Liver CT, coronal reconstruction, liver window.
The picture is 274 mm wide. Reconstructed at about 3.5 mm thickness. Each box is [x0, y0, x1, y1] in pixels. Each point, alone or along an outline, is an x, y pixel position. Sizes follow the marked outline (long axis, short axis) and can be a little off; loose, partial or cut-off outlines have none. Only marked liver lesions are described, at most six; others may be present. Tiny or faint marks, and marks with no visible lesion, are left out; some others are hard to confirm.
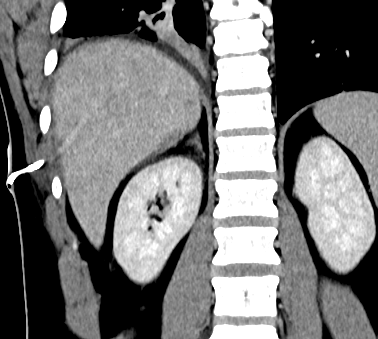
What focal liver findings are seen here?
Hypoattenuating focal lesion in the right lobe, abutting the liver capsule.
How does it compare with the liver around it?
It is hypoattenuating to the liver parenchyma by about 25 HU (60 versus 85 HU).
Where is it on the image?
It lies at (165, 142).